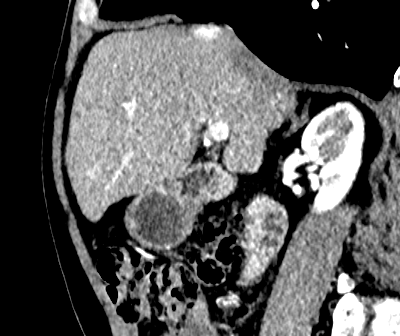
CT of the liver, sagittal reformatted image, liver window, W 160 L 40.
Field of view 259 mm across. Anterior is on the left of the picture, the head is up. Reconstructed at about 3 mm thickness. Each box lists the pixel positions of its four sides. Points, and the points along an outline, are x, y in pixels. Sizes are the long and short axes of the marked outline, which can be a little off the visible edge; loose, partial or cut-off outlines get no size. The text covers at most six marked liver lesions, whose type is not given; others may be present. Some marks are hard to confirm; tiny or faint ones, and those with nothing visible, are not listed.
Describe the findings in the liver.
There is a hyperattenuating lesion in the liver, measuring about 1.7 x 0.8 cm.
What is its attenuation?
Its attenuation is about 125 HU; the adjacent liver is about 60 HU.
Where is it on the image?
It lies within left=195, top=25, right=219, bottom=36.